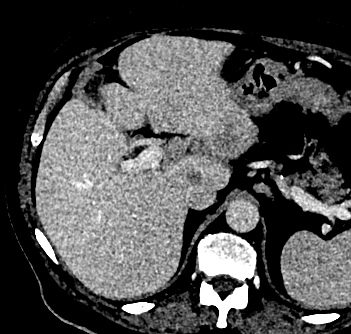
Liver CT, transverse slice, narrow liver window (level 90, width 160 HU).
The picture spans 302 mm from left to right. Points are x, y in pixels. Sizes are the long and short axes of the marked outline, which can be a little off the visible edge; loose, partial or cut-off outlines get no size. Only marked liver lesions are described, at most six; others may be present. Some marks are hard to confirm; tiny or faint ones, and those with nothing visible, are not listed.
Description: This slice shows two marked liver lesions. (1) Faintly hypoattenuating lesion in the left lobe, at (231, 142). This slice passes near its lower end. (2) Rounded hypoattenuating focal lesion, 1.3 x 1.2 cm, in the liver, at (193, 176). Lesion 1 is hypoattenuating to the liver parenchyma by about 10 HU (85 versus 95 HU).
Impression: Multiple liver lesions.